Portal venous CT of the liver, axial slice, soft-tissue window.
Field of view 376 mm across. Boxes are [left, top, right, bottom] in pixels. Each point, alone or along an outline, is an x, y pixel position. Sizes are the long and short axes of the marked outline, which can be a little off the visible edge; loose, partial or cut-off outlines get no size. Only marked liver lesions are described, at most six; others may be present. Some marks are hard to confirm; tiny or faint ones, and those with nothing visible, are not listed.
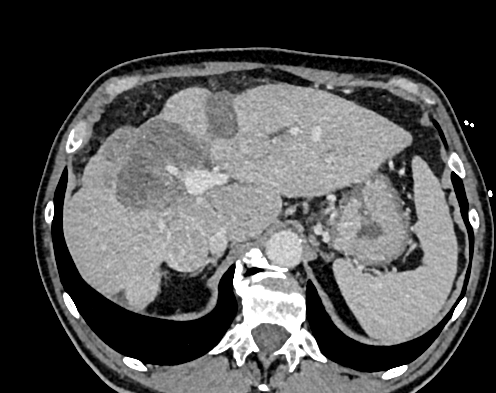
Description: One marked liver lesion appears as two separate parts on this slice. (1a) Large lobulated hypoattenuating part mainly in the right lobe, subcapsular, at (140, 157). (1b) 3.7 x 2.4 cm oval hypoattenuating, poorly enhancing part mainly in the left lobe, subcapsular, within [206, 92, 236, 137]. Part 1a is hypoattenuating to the liver parenchyma by about 50 HU (50 versus 100 HU). It enhances only in part, measuring from about 25 to 80 HU. Its outline is notched, as when neighboring lesions touch.